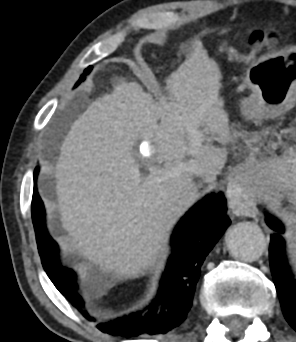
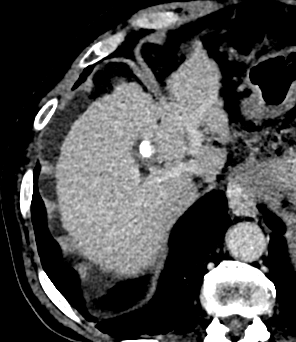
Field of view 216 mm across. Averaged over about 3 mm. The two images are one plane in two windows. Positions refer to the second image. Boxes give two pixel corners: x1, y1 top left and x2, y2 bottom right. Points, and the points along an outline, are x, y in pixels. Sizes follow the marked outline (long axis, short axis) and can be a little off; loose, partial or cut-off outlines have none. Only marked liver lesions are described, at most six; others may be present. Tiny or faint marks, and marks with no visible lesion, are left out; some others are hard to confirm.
CT of the upper abdomen, axial image, soft-tissue window, then liver window.
This slice shows a rounded heterogeneous lesion in the liver, about 2.1 x 1.9 cm. It contains markedly hyperattenuating material (over 300 HU) at (144, 146). Its outline runs through 140,139 149,139 153,141 157,148 156,160 141,167 135,161 132,153 133,147.